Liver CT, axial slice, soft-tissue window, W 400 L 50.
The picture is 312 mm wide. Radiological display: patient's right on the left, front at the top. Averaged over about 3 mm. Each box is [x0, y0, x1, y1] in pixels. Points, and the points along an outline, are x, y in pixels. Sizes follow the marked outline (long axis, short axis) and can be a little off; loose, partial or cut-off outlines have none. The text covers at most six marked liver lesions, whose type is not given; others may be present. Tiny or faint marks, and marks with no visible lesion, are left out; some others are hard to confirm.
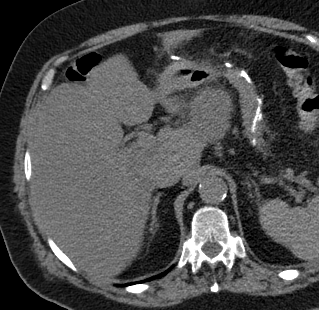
A lesion is seen in the left hepatic lobe; it measures about 5.2 x 4.1 cm on this slice. Outline: 207,89 215,89 219,93 223,93 226,95 229,100 231,107 231,119 227,128 219,136 212,139 200,139 194,136 190,131 190,112 196,98 203,91.